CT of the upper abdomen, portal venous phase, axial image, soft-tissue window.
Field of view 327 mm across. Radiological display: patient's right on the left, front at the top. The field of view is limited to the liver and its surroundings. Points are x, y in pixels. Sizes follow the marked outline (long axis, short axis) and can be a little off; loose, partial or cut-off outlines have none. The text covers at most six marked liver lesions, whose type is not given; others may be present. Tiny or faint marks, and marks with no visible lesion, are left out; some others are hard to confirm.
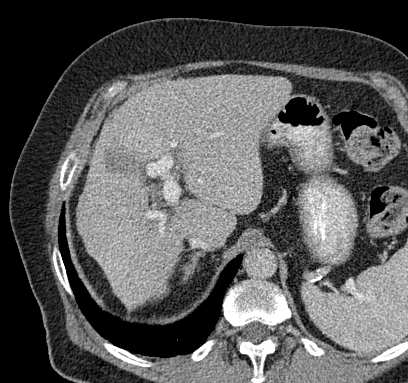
A poorly enhancing, hypoattenuating mass is seen in the right hepatic lobe; it measures about 35 x 24 mm on this slice. Its attenuation is about 60 HU; the adjacent liver is about 100 HU.